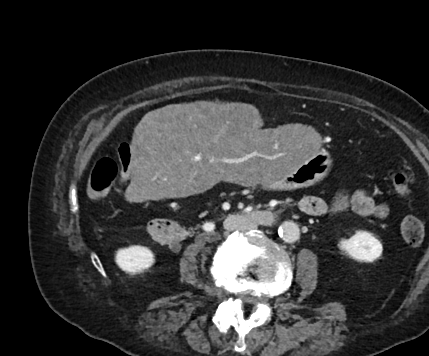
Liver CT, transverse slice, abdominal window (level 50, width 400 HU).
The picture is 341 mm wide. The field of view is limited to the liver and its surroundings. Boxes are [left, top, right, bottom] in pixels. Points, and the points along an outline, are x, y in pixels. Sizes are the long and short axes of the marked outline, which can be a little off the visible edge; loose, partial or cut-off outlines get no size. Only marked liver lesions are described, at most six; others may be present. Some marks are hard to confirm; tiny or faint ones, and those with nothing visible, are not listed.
- Findings: A hypoattenuating lesion is seen in the liver. It is larger on the slices above.
- Position: (206, 111).
- Impression: Hypoattenuating lesion in the liver on this slice.